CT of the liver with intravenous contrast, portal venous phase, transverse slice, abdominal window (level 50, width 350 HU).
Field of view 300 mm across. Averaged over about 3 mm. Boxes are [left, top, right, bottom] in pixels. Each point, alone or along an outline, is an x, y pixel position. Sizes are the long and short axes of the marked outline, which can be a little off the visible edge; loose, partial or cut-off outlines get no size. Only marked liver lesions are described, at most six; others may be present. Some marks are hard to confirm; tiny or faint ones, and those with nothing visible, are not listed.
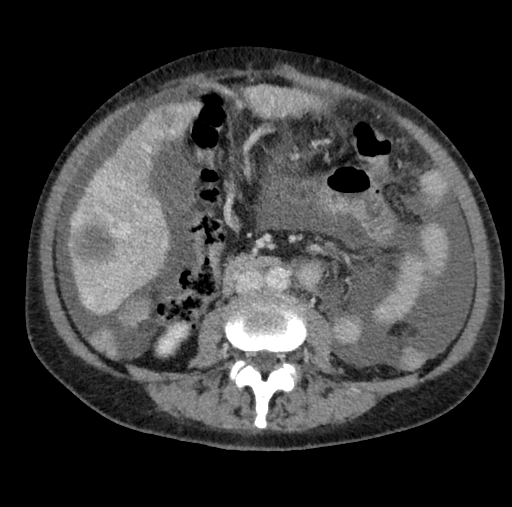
Findings: Two focal liver lesions are marked on this slice. (1) 26 by 24 mm hypoattenuating, poorly enhancing focal lesion in the right lobe, outline 88,225 103,226 112,236 116,243 113,257 101,262 86,263 76,256 73,248 74,236 81,228. (2) Rounded hypoattenuating lesion, 10 by 9 mm, in the liver, outline 164,111 168,111 174,115 174,122 170,127 166,127 161,122 160,115. Lesion 1 measures about 40 HU against about 105 HU in the liver around it.
Conclusion: Two liver lesions, the largest 2.6 cm on this slice.